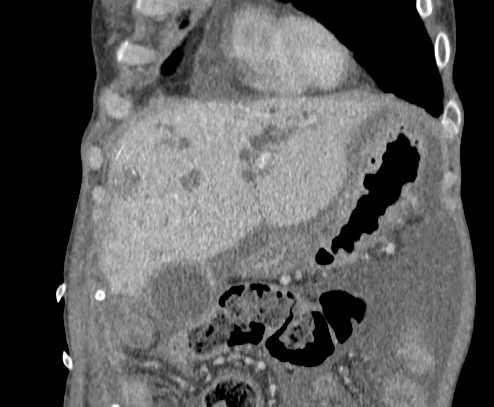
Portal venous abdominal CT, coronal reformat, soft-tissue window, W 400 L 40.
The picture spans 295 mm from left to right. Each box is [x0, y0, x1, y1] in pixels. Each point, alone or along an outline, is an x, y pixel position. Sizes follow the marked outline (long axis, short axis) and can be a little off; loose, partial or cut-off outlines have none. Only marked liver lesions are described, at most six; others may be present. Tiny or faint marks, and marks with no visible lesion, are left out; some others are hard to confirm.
Two marked liver lesions are seen on this plane. (1) Hypoattenuating, poorly enhancing lesion, 20 x 16 mm, in the liver, outline 127,167 135,169 140,180 132,195 127,196 126,198 119,198 114,195 111,190 111,182 122,169 126,169. (2) Hypoattenuating lesion, in the liver, at (191, 180). Only its margin lies in this plane. Lesion 1 is hypoattenuating to the liver parenchyma by about 45 HU (60 versus 105 HU).